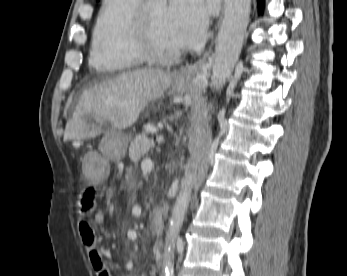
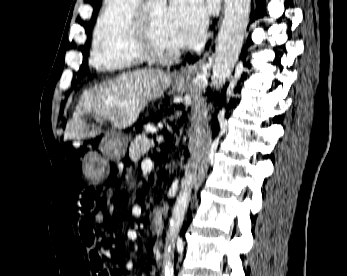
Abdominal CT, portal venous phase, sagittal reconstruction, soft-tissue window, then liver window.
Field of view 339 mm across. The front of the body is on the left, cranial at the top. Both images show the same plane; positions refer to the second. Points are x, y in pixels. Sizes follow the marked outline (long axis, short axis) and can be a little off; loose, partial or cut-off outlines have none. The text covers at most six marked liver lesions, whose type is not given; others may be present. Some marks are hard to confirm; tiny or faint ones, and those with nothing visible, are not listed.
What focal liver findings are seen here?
A poorly enhancing, hypoattenuating lesion is seen in the left liver lobe.
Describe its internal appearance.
It measures about 35 HU against about 80 HU in the liver around it.
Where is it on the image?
Position: (94, 122).